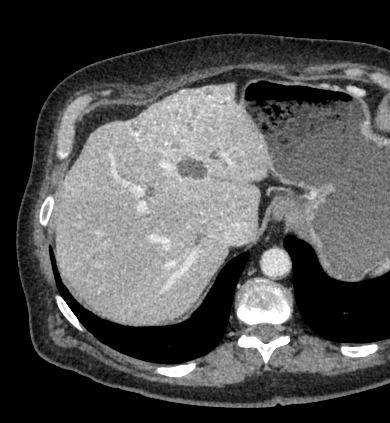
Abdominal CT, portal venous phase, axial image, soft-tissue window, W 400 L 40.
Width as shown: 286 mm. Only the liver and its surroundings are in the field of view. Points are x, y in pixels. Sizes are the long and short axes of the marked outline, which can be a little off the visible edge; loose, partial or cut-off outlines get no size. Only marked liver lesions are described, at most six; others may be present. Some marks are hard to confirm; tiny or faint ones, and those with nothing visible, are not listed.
An oval hypoattenuating focal lesion is seen in the liver; it measures about 22 by 14 mm on this slice. Its attenuation is about 30 HU; the adjacent liver is about 125 HU. It is well defined.